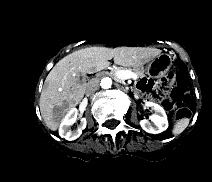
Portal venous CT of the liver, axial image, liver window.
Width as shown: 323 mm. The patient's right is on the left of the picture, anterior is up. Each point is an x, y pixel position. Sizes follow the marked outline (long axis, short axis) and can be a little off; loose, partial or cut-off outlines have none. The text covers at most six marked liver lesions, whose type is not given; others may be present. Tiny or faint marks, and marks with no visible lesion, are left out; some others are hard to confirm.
FINDINGS: At least two marked liver lesions are seen on this slice. (1) 36 by 20 mm ovoid hypoattenuating mass in the right lobe, at (59, 110). (2) 16 by 13 mm hypoattenuating focal lesion in the right lobe, at (80, 78). Lesion 1 is hypoattenuating to the liver parenchyma by about 25 HU (90 versus 115 HU).
Summary: Multiple liver lesions in the right lobe, up to 3.6 cm here.